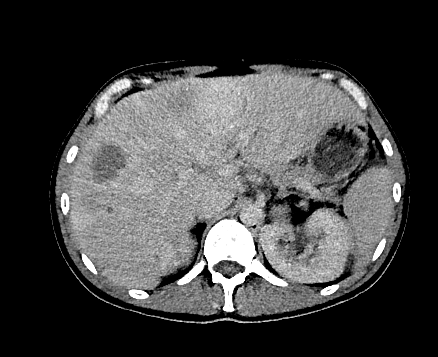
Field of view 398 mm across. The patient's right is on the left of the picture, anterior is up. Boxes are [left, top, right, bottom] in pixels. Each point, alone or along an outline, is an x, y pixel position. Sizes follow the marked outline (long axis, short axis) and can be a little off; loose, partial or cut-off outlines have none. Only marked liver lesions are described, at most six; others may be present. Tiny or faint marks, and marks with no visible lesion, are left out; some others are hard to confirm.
Abdominal CT, transverse slice, liver window, W 150 L 60.
FINDINGS: Three focal liver lesions are marked on this slice. (1) Oval hypoattenuating lesion, in the right lobe, at (109, 159). This slice passes near its lower end. (2) Slightly hypoattenuating focal lesion mainly in the left lobe, at (182, 100). This slice passes near its upper end. (3) Hypoattenuating lesion, 4 mm, in the right liver lobe, within [108, 208, 111, 211]. At this size, lesion 3 is too small to characterize. Lesion 1's attenuation is about 50 HU; the adjacent liver is about 80 HU.
Conclusion: Three liver lesions in both lobes on this slice. All are hypoattenuating to the liver.